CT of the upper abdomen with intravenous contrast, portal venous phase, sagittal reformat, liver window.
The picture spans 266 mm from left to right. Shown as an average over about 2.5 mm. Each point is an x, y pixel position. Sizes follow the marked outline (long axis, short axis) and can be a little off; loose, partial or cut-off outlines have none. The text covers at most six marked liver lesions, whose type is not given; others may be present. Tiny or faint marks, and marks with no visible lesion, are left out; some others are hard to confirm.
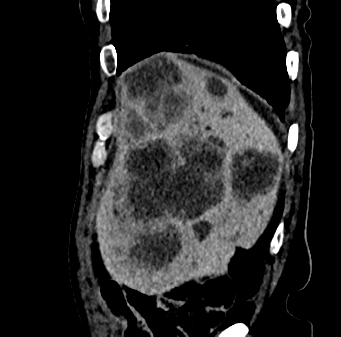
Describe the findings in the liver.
This plane shows four marked areas that join into one lesion outside it. (1a) Large hypoattenuating, poorly enhancing part, in the right lobe, at (165, 183). (1b) 46 x 39 mm hypoattenuating part in the right liver lobe, toward the back, at (253, 173). (1c) 17 x 15 mm rounded hypoattenuating part in the right hepatic lobe, at (202, 228). (1d) 18 x 13 mm hypoattenuating part in the right lobe, at (216, 85).
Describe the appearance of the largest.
Part 1a measures about 40 HU against about 80 HU in the liver around it. It may consist of adjoining lesions.